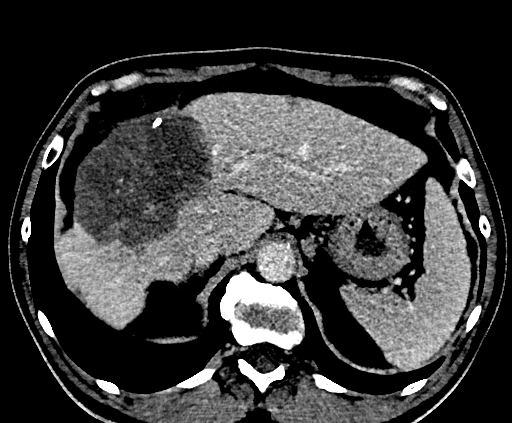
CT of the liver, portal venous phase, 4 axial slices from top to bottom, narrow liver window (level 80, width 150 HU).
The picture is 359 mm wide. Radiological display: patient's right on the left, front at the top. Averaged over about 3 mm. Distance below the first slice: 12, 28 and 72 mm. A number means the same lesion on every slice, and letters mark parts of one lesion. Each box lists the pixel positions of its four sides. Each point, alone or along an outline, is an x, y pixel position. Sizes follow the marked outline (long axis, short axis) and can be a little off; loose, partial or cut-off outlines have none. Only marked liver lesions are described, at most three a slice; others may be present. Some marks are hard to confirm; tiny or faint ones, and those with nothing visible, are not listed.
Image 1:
This slice shows two marked liver lesions. (1) 110 x 78 mm ovoid hypoattenuating mass mainly in the right lobe, abutting the liver capsule, within left=76, top=114, right=210, bottom=247. (2) 7 mm hypoattenuating lesion in the left lobe, within left=288, top=98, right=297, bottom=107. At this size, lesion 2 is too small to characterize. Lesion 1 is hypoattenuating to the liver parenchyma by about 50 HU (40 versus 90 HU). It contains markedly hyperattenuating material (over 500 HU) at (154, 124).
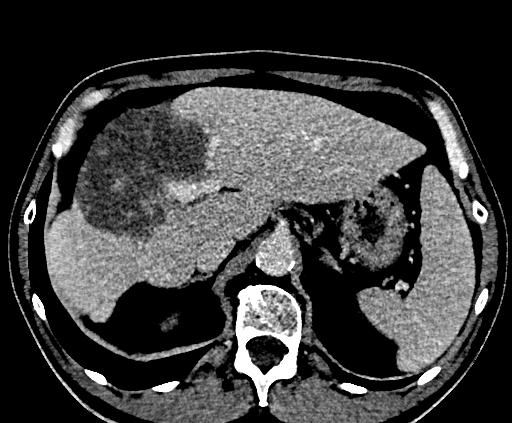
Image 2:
(1) There is a poorly enhancing, hypoattenuating lesion mostly in the right hepatic lobe, subcapsular, measuring about 104 x 75 mm. It measures about 40 HU against about 95 HU in the liver around it. Its bounding box is left=76, top=109, right=207, bottom=238.
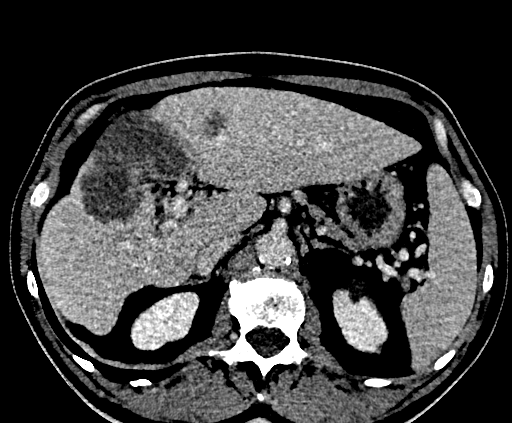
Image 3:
This slice shows two marked areas that join into one lesion outside it. (1a) 82 x 54 mm hypoattenuating, poorly enhancing part mostly in the right hepatic lobe, within left=80, top=115, right=188, bottom=222. (1b) 20 x 15 mm hypoattenuating, poorly enhancing part mostly in the left hepatic lobe, within left=203, top=110, right=226, bottom=136. Part 1a is hypoattenuating to the liver parenchyma by about 50 HU (40 versus 90 HU).
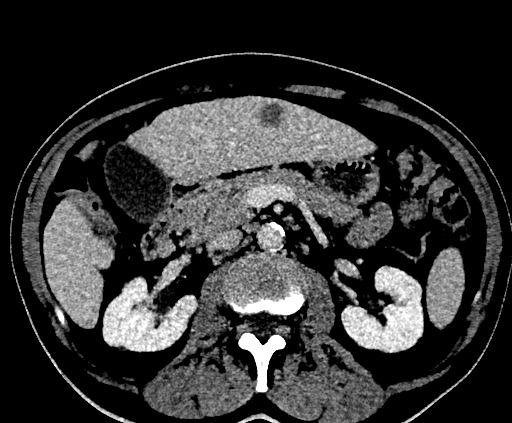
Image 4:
(3) There is a round hypoattenuating, poorly enhancing lesion in the left liver lobe, measuring about 20 x 19 mm. It measures about 55 HU against about 100 HU in the liver around it. Its bounding box is left=258, top=102, right=284, bottom=127.
Impression: These slices show three marked liver lesions in both lobes. The largest spans 108 mm transverse, 98 mm anteroposterior and 104 mm craniocaudal, volume about 400 mL.